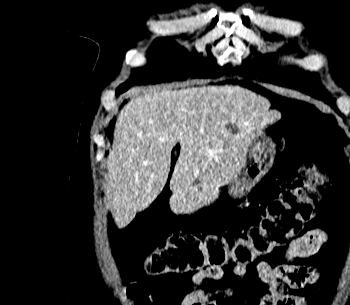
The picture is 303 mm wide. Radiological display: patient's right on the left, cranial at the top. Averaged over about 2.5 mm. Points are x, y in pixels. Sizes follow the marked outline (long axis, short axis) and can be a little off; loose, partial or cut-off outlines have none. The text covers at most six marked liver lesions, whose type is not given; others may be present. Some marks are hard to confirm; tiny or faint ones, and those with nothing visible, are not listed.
Liver CT with intravenous contrast, portal venous phase, coronal reconstruction, liver window.
{"findings": "Oval hypoattenuating lesion in the left liver lobe, about 12 x 9 mm.", "appearance": "Its attenuation is about 40 HU; the adjacent liver is about 85 HU.", "position": "(231, 127).", "impression": "Oval hypoattenuating lesion in the left liver lobe, up to 1.2 cm here."}